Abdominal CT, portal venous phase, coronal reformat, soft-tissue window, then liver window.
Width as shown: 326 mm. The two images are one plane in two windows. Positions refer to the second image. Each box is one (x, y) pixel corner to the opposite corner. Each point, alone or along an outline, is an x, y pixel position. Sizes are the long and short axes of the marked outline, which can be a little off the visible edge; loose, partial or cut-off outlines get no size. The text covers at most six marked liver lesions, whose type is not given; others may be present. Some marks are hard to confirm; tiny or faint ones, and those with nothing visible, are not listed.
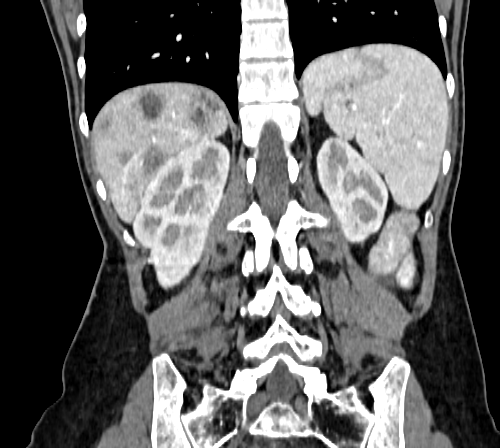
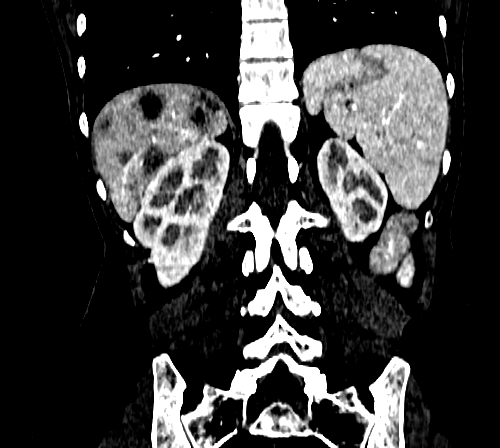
{"findings": "There are five marked areas on this plane; they are parts of four liver lesions. (1) 26 x 18 mm hypoattenuating focal lesion mainly in the right lobe, abutting the liver capsule, within (189, 92) to (220, 130). (2) Hypoattenuating focal lesion, 22 x 17 mm, in the right liver lobe, within (139, 90) to (164, 121). (3a) Hypoattenuating, poorly enhancing part, 19 x 16 mm, in the right lobe, within (143, 147) to (166, 174). (4) Hypoattenuating lesion, 8 mm, in the right hepatic lobe, subcapsular, within (97, 120) to (108, 130). (3b) Hypoattenuating part, 8 mm, in the right hepatic lobe, within (121, 152) to (131, 162).", "appearance": "Lesion 1's attenuation is about 65 HU; the adjacent liver is about 135 HU. It is partially enhancing, ranging from about 15 to 105 HU.", "impression": "Multiple liver lesions in the right lobe, up to 2.6 cm here. All are hypoattenuating to the liver."}